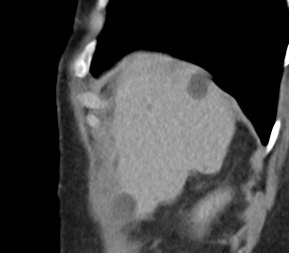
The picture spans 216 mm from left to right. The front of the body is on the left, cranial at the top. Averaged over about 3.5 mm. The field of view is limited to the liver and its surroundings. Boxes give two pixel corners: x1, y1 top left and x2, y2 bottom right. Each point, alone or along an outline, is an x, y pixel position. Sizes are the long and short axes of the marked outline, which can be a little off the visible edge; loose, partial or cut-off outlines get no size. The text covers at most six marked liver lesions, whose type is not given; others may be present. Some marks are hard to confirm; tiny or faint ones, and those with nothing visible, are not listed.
Abdominal CT, portal venous phase, sagittal reconstruction, soft-tissue window.
FINDINGS: At least two marked liver lesions are seen on this plane. (1) 2.0 x 1.5 cm oval hypoattenuating lesion in the right lobe, toward the back, outline 194,74 203,74 206,76 207,80 206,94 203,98 200,99 191,97 187,89 191,76. (2) Round hypoattenuating lesion, 1.7 x 1.4 cm, in the right hepatic lobe, outline 120,195 127,195 133,203 133,208 131,212 126,216 122,216 118,213 114,206 115,199. Lesion 1 is hypoattenuating to the liver parenchyma by about 75 HU (15 versus 90 HU). It is well circumscribed.
IMPRESSION: Multiple liver lesions in the right lobe, up to 2.0 cm here.